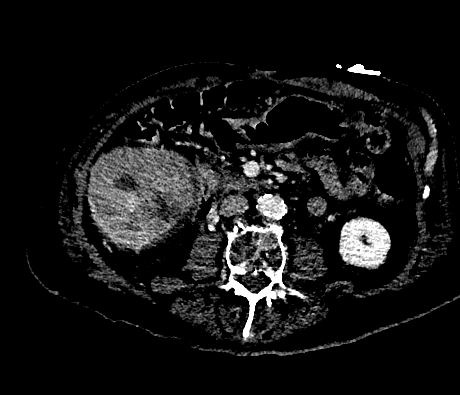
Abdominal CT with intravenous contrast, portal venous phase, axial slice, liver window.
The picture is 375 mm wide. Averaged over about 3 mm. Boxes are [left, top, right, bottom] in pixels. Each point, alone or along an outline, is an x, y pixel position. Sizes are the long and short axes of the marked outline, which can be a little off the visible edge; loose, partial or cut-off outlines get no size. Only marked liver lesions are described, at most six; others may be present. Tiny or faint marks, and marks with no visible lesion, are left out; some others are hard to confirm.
On this image: A lesion is seen mostly in the right hepatic lobe; it measures about 84 x 70 mm on this slice. It shows heterogeneous contrast enhancement, from about 40 to 105 HU. Location on the image: [91, 147, 191, 234].
IMPRESSION: Lesion mostly in the right hepatic lobe, up to 8.4 cm here.